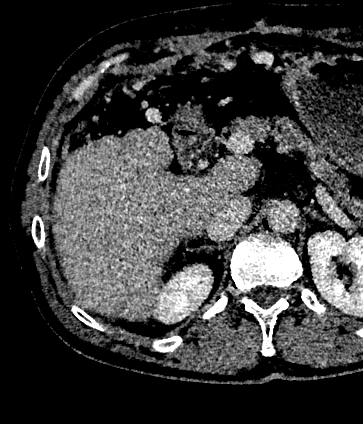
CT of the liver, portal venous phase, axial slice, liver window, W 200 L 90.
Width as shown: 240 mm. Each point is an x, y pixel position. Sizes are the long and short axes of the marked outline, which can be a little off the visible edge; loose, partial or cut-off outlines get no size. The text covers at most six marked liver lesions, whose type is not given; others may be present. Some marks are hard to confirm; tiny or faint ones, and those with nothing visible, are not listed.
- Findings: No marked lesion here. Liver attenuation is about 95 HU.